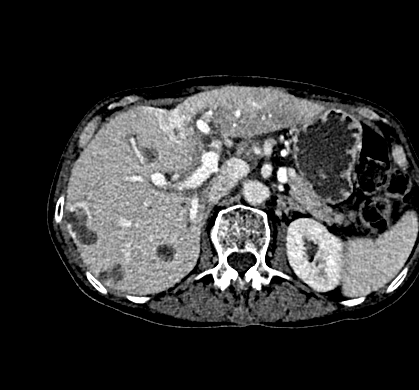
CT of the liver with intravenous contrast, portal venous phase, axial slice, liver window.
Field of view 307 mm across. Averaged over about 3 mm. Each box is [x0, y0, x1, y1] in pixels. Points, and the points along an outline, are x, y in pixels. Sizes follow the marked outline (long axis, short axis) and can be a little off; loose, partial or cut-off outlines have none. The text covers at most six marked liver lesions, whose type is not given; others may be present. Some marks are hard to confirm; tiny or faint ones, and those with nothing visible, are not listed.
Four focal liver lesions are marked on this slice. (1) Poorly enhancing, hypoattenuating focal lesion in the right hepatic lobe, at (77, 220). It is larger on the slices above. (2) 20 x 12 mm oval hypoattenuating, poorly enhancing lesion in the right liver lobe, toward the back, within [97, 265, 123, 282]. (3) Hypoattenuating lesion, 14 x 12 mm, in the right hepatic lobe, posteriorly, within [157, 245, 174, 260]. (4) Hypoattenuating, poorly enhancing lesion, in the right hepatic lobe, at (150, 155). It is larger on the slices above. Lesion 1 measures about 45 HU against about 100 HU in the liver around it.